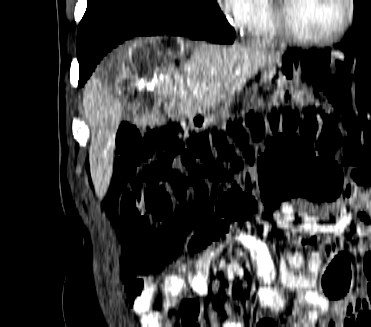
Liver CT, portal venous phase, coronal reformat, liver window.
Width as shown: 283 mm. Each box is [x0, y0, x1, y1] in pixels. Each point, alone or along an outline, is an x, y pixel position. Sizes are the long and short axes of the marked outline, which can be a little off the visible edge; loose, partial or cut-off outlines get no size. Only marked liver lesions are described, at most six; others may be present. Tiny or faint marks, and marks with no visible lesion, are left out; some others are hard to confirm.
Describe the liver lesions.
This plane shows a large lesion with heterogeneous contrast enhancement mostly in the right hepatic lobe, abutting the liver capsule.
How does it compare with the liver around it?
Its values run from about 50 to 150 HU.
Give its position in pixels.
Position: (138, 70).